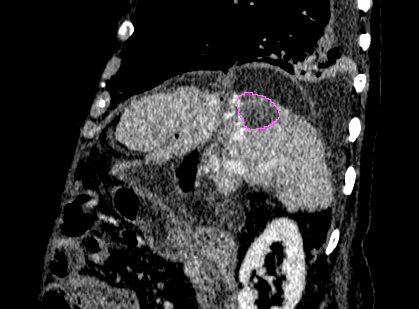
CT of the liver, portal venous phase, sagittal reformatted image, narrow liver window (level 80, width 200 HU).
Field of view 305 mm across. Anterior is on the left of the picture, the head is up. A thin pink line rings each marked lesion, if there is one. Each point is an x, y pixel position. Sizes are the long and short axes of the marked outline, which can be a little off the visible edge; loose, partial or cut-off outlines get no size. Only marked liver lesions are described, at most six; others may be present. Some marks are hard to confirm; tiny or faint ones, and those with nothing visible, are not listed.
There is a hypoattenuating lesion in the right hepatic lobe, measuring about 3.2 x 2.5 cm. It measures about 55 HU against about 100 HU in the liver around it. It is partially enhancing, ranging from about 25 to 85 HU.